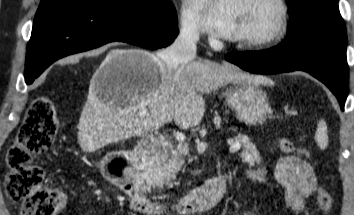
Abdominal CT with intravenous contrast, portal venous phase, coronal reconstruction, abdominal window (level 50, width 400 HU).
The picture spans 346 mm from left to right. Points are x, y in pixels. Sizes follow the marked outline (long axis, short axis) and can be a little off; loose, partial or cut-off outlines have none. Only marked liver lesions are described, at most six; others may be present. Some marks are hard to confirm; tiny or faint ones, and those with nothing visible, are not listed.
Description: There is a poorly enhancing, hypoattenuating lesion in the liver, subcapsular, measuring about 68 by 56 mm. It is hypoattenuating to the liver parenchyma by about 65 HU (35 versus 100 HU).
IMPRESSION: Poorly enhancing, hypoattenuating lesion, 6.8 cm, in the liver.